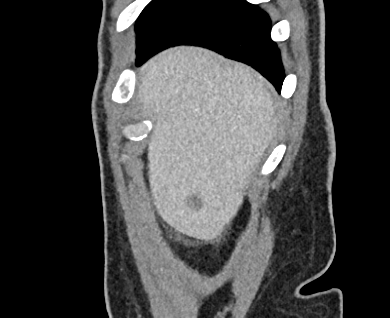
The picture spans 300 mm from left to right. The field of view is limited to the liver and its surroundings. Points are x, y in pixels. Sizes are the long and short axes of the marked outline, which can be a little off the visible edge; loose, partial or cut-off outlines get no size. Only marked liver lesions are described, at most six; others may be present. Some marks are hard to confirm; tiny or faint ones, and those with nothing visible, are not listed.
CT of the liver, portal venous phase, sagittal reformatted image, abdominal window (level 40, width 400 HU).
FINDINGS: This plane shows a rounded hypoattenuating, poorly enhancing focal lesion in the right liver lobe, about 14 by 12 mm. Its attenuation is about 50 HU; the adjacent liver is about 115 HU. Position: (194, 201).
IMPRESSION: Rounded hypoattenuating, poorly enhancing focal lesion, 1.4 cm, in the right liver lobe.